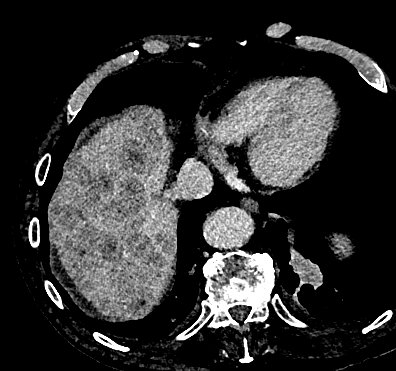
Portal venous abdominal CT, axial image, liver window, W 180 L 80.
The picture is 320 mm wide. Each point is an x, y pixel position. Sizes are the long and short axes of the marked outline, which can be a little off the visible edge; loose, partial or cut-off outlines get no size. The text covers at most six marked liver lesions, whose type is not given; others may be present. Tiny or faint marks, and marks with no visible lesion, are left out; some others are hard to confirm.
Findings: One marked liver lesion appears as at least five separate parts on this slice. (1a) Large faintly hypoattenuating part in the right lobe, at (134, 265). This slice passes near its upper end. (1b) Hypoattenuating part, in the right lobe, at (132, 205). It is larger on the slices below. (1c) Mildly hypoattenuating part in the right liver lobe, at (68, 217). It is larger on the slices below. (1d) Hypoattenuating part in the right lobe, at (97, 185). This slice passes near its upper end. (1e) Hypoattenuating, poorly enhancing part, mainly in the right lobe, at (132, 155). It is larger on the slices below. Part 1a's attenuation is about 75 HU; the adjacent liver is about 90 HU. It may consist of adjoining lesions.